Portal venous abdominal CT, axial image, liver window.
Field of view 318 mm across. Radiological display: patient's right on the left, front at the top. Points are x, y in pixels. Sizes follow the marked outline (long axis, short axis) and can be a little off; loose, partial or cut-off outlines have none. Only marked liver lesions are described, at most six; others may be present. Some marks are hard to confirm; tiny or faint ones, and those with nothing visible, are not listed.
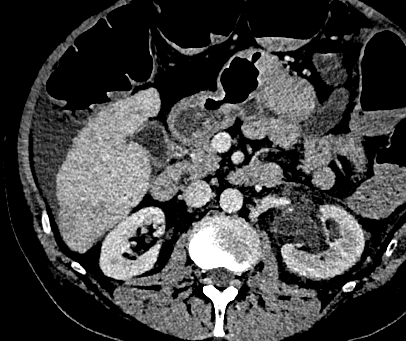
{"findings": "Slightly hypoattenuating lesion in the right hepatic lobe. It is larger on the slices above.", "appearance": "It is hypoattenuating to the liver parenchyma by about 15 HU (55 versus 70 HU).", "position": "(100, 207).", "impression": "Slightly hypoattenuating lesion in the right hepatic lobe on this slice."}